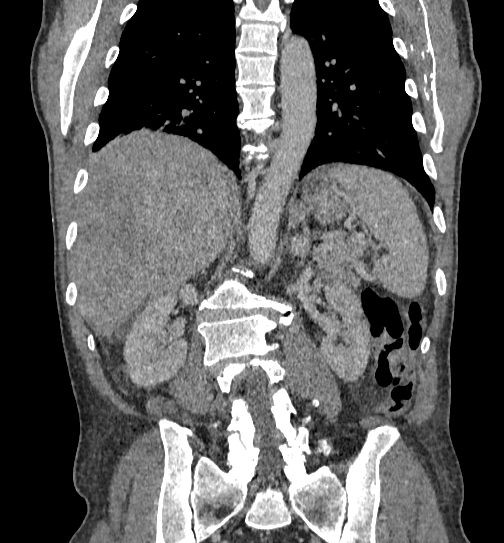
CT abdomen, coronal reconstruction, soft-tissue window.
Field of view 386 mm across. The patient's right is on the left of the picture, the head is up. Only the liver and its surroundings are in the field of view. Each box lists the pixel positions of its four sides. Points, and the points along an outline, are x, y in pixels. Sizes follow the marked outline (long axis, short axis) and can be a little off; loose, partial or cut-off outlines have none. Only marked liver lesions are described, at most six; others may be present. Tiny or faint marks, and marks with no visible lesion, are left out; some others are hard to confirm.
Findings: There is a heterogeneous mass in the right liver lobe. Location on the image: (110, 223).
IMPRESSION: Heterogeneous mass in the right liver lobe.